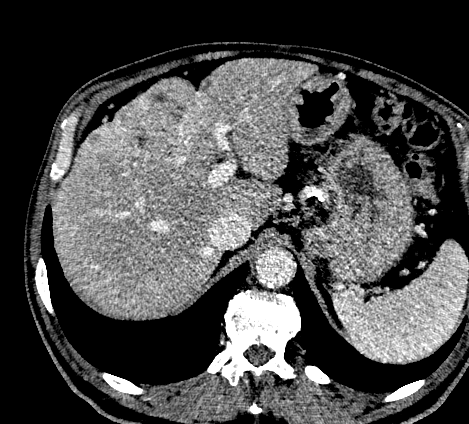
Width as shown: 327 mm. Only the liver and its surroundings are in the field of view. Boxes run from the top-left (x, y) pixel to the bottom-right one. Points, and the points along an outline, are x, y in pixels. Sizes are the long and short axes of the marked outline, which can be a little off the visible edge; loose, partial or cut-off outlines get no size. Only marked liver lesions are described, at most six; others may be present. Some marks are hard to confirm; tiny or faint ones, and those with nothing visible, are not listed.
Portal venous liver CT, axial slice, liver window.
Findings: Three focal liver lesions are marked on this slice. (1) Mass with heterogeneous enhancement in the liver, abutting the liver capsule, at (153, 128). (2) Hypoattenuating lesion in the right liver lobe, at (103, 160). This slice passes near its upper end. (3) Hypoattenuating focal lesion in the right lobe, at (95, 138). Lesion 1 could be a cluster of lesions or two adjacent lesions that have merged.
IMPRESSION: Multiple liver lesions.